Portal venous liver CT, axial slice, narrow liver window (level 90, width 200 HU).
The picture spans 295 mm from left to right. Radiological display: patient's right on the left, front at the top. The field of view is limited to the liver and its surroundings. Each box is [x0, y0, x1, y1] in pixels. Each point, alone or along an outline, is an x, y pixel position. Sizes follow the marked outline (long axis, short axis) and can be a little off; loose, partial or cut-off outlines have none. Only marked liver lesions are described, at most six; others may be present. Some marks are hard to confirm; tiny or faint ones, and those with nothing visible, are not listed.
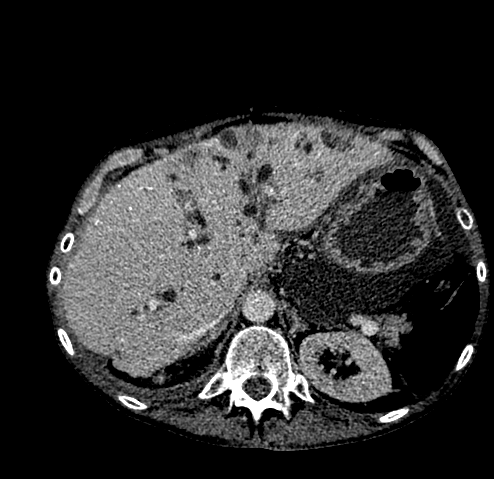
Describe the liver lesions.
There are four marked areas on this slice; they are parts of three liver lesions. (1a) Hypoattenuating part in the left lobe, at (248, 138). This slice passes near its upper end. (1b) Hypoattenuating part in the liver, at (188, 158). This slice passes near its upper end. (2) Poorly enhancing, hypoattenuating focal lesion, in the left lobe, at (333, 140). (3) 0.4 cm hypoattenuating focal lesion in the right hepatic lobe, within [115, 351, 120, 356]. At this size, lesion 3 is too small to characterize.
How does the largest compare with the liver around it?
Part 1a's attenuation is about 70 HU; the adjacent liver is about 100 HU.